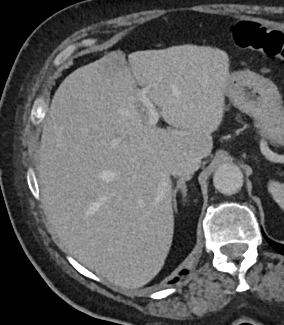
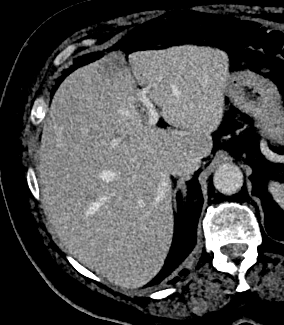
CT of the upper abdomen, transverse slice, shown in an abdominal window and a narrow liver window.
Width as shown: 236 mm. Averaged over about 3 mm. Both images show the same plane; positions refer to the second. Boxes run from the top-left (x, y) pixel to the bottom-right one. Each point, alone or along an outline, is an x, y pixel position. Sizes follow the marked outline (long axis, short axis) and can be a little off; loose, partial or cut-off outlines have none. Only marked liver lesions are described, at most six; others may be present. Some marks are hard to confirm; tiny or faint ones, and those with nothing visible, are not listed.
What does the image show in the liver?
Round hypoattenuating lesion mainly in the right lobe, subcapsular, about 21 x 18 mm.
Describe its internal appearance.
It is hypoattenuating to the liver parenchyma by about 20 HU (55 versus 75 HU).
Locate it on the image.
Its edge follows 111,54 120,55 126,63 126,66 124,68 113,74 107,73 102,67 102,62 107,56.